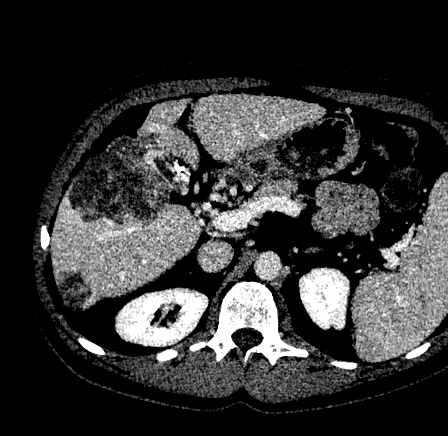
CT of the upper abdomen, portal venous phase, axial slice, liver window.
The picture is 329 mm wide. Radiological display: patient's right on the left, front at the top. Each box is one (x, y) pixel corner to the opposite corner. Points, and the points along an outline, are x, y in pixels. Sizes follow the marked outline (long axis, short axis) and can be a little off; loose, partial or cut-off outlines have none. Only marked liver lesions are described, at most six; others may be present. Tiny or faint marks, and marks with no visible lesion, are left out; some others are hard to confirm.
Two focal liver lesions are marked on this slice. (1) Hypoattenuating lesion, 7.5 x 6.3 cm, mostly in the right hepatic lobe, subcapsular, within (69, 137) to (169, 222). (2) 2.6 x 2.1 cm poorly enhancing, hypoattenuating lesion in the right hepatic lobe, toward the back, subcapsular, within (60, 273) to (90, 307). Lesion 1's attenuation is about 55 HU; the adjacent liver is about 115 HU. It is partially enhancing, ranging from about 30 to 100 HU.